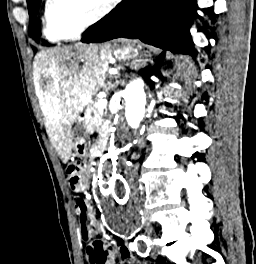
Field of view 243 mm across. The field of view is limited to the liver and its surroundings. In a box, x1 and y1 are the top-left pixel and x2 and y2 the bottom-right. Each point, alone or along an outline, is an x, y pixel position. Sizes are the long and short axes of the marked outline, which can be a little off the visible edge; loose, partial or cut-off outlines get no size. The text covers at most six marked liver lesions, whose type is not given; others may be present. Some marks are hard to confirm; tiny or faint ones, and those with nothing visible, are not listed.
Abdominal CT, sagittal reformat, narrow liver window (level 60, width 160 HU).
{"findings": "Two marked liver lesions are seen on this plane. (1) Hypoattenuating lesion, 3.1 x 2.7 cm, in the left hepatic lobe, within x1=57 y1=45 x2=88 y2=73. (2) 1.8 x 1.4 cm lesion in the left hepatic lobe, within x1=38 y1=74 x2=51 y2=91.", "appearance": "Lesion 1 measures about 75 HU against about 95 HU in the liver around it.", "impression": "Multiple liver lesions in the left lobe, up to 3.1 cm here."}